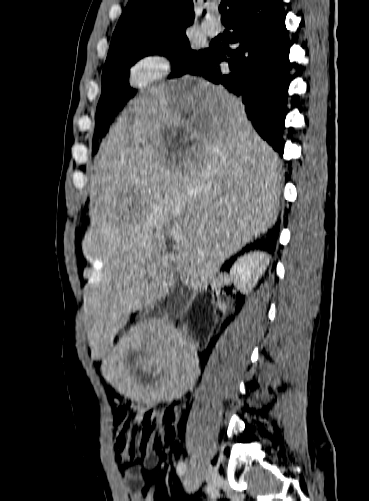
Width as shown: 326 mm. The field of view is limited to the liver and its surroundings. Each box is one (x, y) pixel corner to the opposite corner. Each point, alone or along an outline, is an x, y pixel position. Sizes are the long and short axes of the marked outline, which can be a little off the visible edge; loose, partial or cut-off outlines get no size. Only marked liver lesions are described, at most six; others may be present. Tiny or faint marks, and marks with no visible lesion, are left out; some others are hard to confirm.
Liver CT, sagittal reformat, liver window, W 180 L 70.
FINDINGS: There are at least four marked areas on this plane; they are parts of at least three liver lesions. (1a) Large slightly hypoattenuating part, in the liver, subcapsular, at (189, 116). (2) Lesion, in the liver, at (152, 375). This plane passes near its edge. (3) Mildly hypoattenuating lesion, in the liver, at (131, 209). (1b) 10 by 8 mm hypoattenuating part in the left liver lobe, within (127, 111) to (135, 121). Part 1a measures about 65 HU against about 80 HU in the liver around it.
IMPRESSION: Multiple liver lesions.